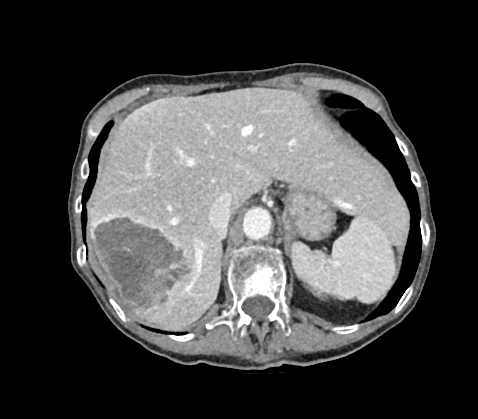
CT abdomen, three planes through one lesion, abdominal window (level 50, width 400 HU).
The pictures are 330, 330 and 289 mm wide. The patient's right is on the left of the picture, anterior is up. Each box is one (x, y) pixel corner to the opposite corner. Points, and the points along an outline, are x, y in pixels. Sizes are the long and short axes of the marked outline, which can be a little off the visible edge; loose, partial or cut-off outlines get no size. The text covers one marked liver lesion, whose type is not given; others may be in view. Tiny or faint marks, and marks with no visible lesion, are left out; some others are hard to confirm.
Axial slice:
A hypoattenuating lesion is seen in the right liver lobe; it measures about 71 x 55 mm on this slice. It is hypoattenuating to the liver parenchyma by about 90 HU (50 versus 140 HU). Its attenuation is heterogeneous, from about 25 to 100 HU. It is well defined. It lies within (95, 219) to (188, 306).
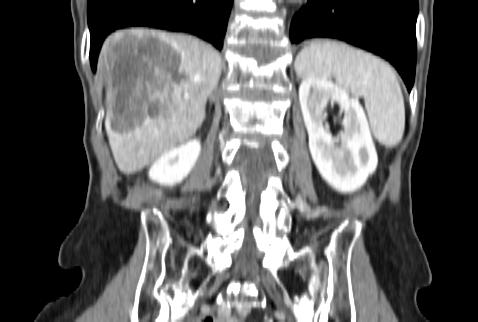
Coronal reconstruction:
72 x 59 mm. Location on the image: (101, 32) to (187, 132).
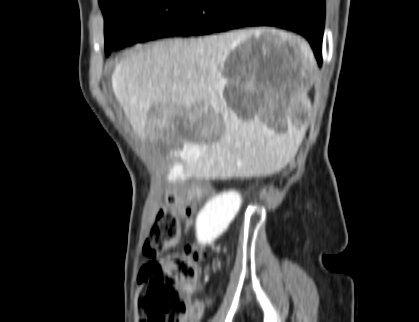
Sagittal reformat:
73 x 57 mm. Position: (222, 29) to (306, 132).
IMPRESSION: The lesion is 6.6 x 7.0 x 7.2 cm in extent (transverse x anteroposterior x craniocaudal), about 130 mL.